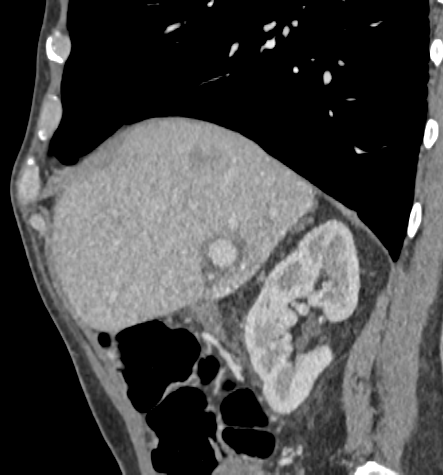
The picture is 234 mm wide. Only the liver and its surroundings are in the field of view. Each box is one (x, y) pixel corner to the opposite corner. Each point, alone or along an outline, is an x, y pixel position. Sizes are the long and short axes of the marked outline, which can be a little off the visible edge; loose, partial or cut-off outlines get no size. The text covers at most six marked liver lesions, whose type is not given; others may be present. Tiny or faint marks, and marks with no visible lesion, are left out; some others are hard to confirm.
CT of the upper abdomen with intravenous contrast, portal venous phase, sagittal reconstruction, abdominal window (level 40, width 400 HU).
FINDINGS: A hypoattenuating lesion is seen in the liver; it measures about 17 x 14 mm on this plane. It is hypoattenuating to the liver parenchyma by about 25 HU (70 versus 95 HU). Its edge follows 196,144 203,144 204,146 211,146 217,149 220,155 217,164 206,169 193,169 189,164 189,153 190,149.
IMPRESSION: Hypoattenuating lesion in the liver, up to 1.7 cm here.